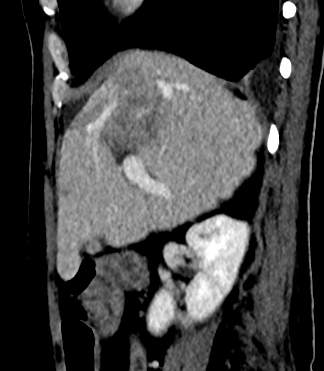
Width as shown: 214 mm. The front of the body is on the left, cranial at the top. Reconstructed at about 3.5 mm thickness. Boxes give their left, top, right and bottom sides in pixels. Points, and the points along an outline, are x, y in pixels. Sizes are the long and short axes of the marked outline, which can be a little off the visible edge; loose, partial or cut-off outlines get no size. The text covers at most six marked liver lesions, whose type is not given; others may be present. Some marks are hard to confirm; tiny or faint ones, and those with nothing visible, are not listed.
CT of the liver, portal venous phase, sagittal reformat, liver window, W 200 L 90.
There is a hypoattenuating lesion in the liver. It is hypoattenuating to the liver parenchyma by about 20 HU (80 versus 100 HU). It shows heterogeneous contrast enhancement, from about 60 to 120 HU. Position: (133, 117).